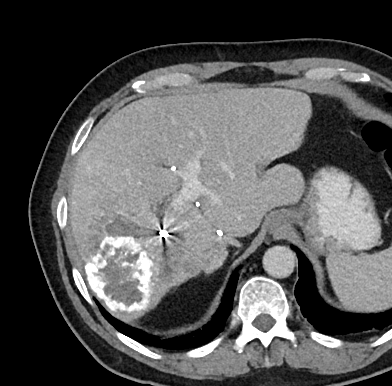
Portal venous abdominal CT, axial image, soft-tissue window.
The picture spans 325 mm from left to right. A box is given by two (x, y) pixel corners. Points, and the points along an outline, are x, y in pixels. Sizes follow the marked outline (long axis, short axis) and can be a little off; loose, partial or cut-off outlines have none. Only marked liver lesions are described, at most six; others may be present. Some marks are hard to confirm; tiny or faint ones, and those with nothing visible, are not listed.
FINDINGS: This slice shows a large heterogeneous mass lesion in the right lobe. It contains markedly hyperattenuating material (over 300 HU) at (145, 265). Position: (123, 262).
Summary: Large heterogeneous mass lesion in the right lobe.